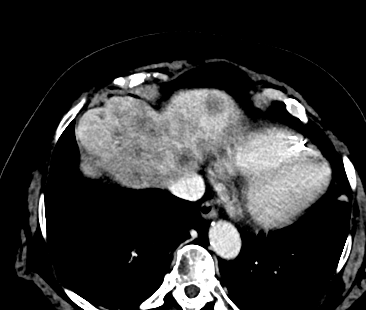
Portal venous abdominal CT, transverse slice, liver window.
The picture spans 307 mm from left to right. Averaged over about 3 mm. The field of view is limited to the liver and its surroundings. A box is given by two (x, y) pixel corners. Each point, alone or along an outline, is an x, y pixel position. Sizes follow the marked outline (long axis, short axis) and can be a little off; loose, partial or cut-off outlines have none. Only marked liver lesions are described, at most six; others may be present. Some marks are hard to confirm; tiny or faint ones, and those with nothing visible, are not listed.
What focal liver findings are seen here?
This slice shows at least eight marked areas, which belong to at least six liver lesions. (1a) Faintly hypoattenuating part, in the liver, at (145, 123). This slice passes near its upper end. (1b) Hypoattenuating part in the left hepatic lobe, at (215, 104). This slice passes near its upper end. (2a) 19 x 17 mm round hypoattenuating, poorly enhancing part in the left hepatic lobe, within (175, 150)-(195, 169). (2b) Hypoattenuating part in the left lobe, at (203, 144). (3) Hypoattenuating lesion, 9 mm, in the liver, within (113, 128)-(123, 136). (4) Hypoattenuating focal lesion in the liver, at (136, 175).
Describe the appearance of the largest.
Part 1a is hypoattenuating to the liver parenchyma by about 15 HU (75 versus 90 HU).